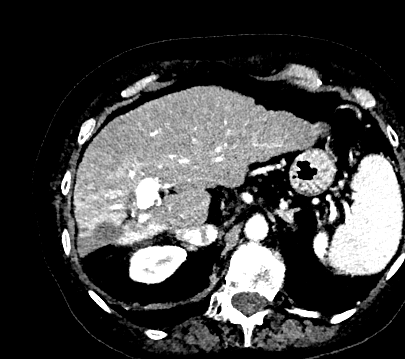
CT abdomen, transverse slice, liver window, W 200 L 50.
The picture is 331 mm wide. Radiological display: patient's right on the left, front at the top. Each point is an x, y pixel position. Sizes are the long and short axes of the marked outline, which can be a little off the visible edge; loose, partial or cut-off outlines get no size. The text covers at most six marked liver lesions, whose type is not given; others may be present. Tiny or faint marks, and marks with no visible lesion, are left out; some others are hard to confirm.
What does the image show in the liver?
A hypoattenuating lesion is seen in the right lobe.
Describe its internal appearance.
Its attenuation is about 40 HU; the adjacent liver is about 90 HU.
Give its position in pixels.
Position: (106, 231).